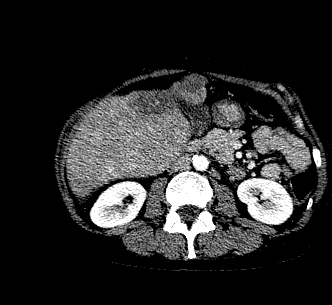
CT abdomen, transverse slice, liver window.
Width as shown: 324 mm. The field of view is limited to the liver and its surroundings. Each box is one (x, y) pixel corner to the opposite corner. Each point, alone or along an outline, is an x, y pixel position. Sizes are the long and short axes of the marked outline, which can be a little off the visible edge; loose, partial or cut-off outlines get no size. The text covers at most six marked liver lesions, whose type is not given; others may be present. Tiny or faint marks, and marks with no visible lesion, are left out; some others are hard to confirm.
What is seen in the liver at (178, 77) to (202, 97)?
Hypoattenuating focal lesion in the left hepatic lobe, subcapsular, about 26 by 21 mm. Its attenuation is about 50 HU; the adjacent liver is about 85 HU.
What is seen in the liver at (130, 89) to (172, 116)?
Oval hypoattenuating mass lesion in the liver, subcapsular, about 42 by 26 mm. It is hypoattenuating to the liver parenchyma by about 25 HU (55 versus 80 HU).